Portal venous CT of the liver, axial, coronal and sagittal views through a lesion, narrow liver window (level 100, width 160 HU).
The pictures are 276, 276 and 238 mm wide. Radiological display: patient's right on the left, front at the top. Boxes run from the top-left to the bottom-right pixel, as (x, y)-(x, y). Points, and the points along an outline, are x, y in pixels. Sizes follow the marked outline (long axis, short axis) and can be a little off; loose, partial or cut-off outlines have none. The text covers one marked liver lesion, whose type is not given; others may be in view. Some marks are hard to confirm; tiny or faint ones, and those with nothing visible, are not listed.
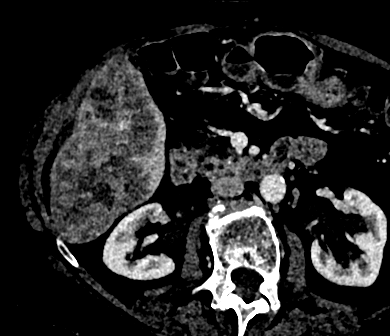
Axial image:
A lesion is seen mainly in the right lobe, subcapsular; it measures about 134 by 70 mm on this slice. It enhances only in part, measuring from about 35 to 95 HU. It lies within (51, 57)-(157, 240).
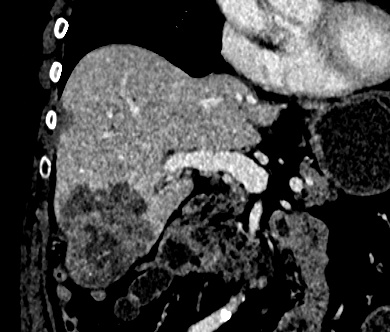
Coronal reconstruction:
78 by 73 mm. Position: (58, 181)-(154, 285).
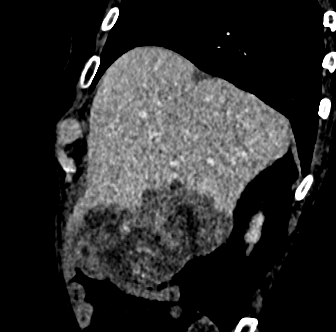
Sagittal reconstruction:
117 by 67 mm. Location on the image: (66, 180)-(230, 286).
Impression: The lesion has a longest axial diameter of 136 mm over all slices, spans 83 mm from top to bottom and holds about 270 mL.